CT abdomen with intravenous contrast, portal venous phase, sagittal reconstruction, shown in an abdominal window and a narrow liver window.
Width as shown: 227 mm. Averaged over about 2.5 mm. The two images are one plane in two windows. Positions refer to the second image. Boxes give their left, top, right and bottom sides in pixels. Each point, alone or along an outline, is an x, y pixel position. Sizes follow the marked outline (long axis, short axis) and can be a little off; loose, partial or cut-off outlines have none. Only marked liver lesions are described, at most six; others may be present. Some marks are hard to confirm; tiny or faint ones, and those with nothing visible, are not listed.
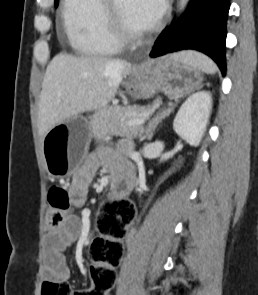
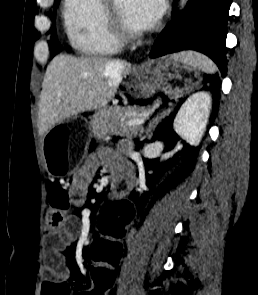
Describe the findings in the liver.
Rounded hyperattenuating lesion in the left lobe, about 17 by 15 mm.
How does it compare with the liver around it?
It measures about 160 HU against about 110 HU in the liver around it.
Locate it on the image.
Position: left=106, top=61, right=122, bottom=80.